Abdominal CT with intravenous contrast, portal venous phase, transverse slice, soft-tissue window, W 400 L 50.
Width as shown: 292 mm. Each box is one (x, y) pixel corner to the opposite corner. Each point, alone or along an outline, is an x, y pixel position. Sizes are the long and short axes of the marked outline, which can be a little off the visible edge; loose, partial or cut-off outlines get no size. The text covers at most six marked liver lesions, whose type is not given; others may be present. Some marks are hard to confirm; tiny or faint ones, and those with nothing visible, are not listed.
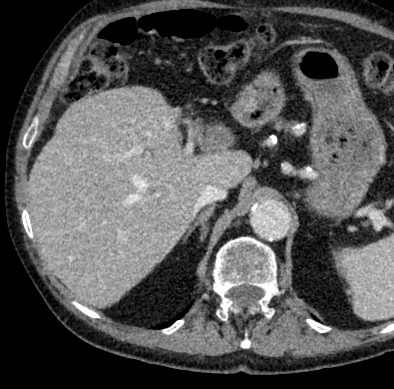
Description: Hypoattenuating, poorly enhancing lesion mostly in the left hepatic lobe, abutting the liver capsule, about 21 by 16 mm. It is hypoattenuating to the liver parenchyma by about 50 HU (50 versus 100 HU). Its edge follows 214,127 222,127 225,129 228,133 229,141 219,150 211,152 204,147 203,141 206,134.
Impression: Hypoattenuating, poorly enhancing lesion mostly in the left hepatic lobe, up to 2.1 cm here.